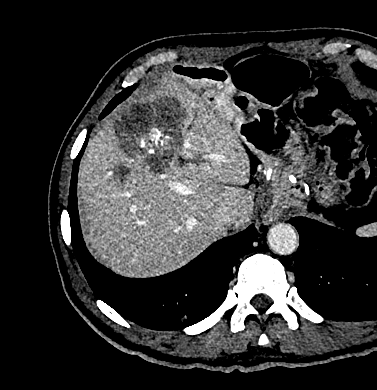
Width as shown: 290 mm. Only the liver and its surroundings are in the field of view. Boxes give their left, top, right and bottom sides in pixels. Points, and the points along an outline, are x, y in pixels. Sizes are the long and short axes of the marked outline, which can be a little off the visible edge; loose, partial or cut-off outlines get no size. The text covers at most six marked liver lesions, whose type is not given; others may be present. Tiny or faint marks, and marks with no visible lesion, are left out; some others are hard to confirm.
Liver CT with intravenous contrast, portal venous phase, axial image, liver window.
One marked liver lesion appears as two separate parts on this slice. (1a) Round hypoattenuating part, 61 x 56 mm, mainly in the right lobe, outline (164, 96) (177, 98) (185, 112) (186, 117) (181, 130) (182, 145) (176, 151) (168, 166) (162, 172) (155, 173) (146, 165) (130, 159) (122, 153) (118, 146) (117, 139) (112, 128) (112, 120) (119, 110) (132, 103) (149, 101). (1b) Round poorly enhancing, hypoattenuating part, 15 x 12 mm, in the right lobe, outline (121, 163) (127, 165) (129, 168) (129, 174) (122, 182) (114, 174) (114, 168). Part 1a's attenuation is about 65 HU; the adjacent liver is about 110 HU. It enhances only in part, measuring from about 35 to 140 HU.